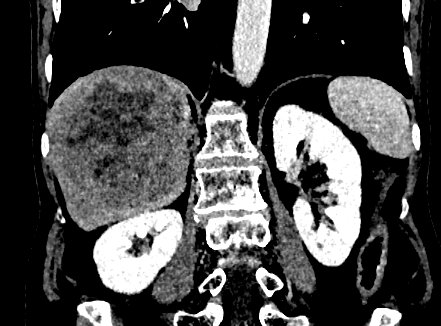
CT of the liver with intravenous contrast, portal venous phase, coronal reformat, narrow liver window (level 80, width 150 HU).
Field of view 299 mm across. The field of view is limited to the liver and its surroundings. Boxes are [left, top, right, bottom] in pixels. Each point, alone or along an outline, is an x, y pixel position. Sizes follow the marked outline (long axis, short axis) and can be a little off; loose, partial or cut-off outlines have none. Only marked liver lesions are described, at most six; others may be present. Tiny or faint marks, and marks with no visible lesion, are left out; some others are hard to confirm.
- Findings: Large hypoattenuating mass lesion in the right hepatic lobe.
- Appearance: It is hypoattenuating to the liver parenchyma by about 25 HU (55 versus 80 HU). It is partially enhancing, ranging from about 20 to 80 HU.
- Position: (120, 148).
- Impression: Large hypoattenuating mass lesion in the right hepatic lobe.